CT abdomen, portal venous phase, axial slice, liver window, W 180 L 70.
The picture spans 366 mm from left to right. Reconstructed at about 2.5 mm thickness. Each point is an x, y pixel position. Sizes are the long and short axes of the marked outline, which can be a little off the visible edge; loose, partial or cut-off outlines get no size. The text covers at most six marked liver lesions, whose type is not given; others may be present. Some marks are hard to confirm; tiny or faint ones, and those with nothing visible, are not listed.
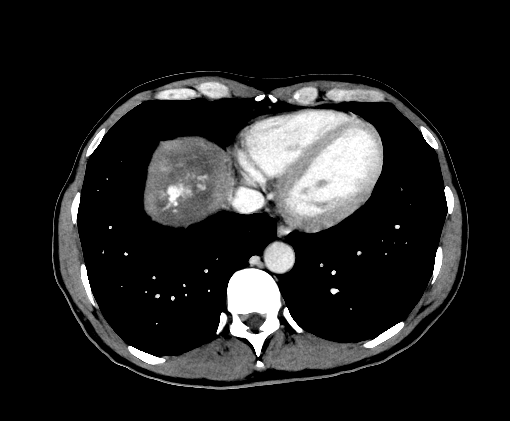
{"findings": "A mass lesion with heterogeneous enhancement is seen in the liver. This slice passes near its upper end.", "appearance": "It ranges from about 40 to 120 HU.", "position": "(185, 185).", "impression": "Mass lesion with heterogeneous enhancement in the liver on this slice."}